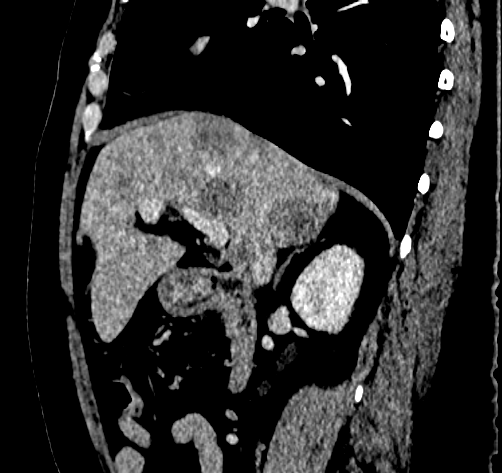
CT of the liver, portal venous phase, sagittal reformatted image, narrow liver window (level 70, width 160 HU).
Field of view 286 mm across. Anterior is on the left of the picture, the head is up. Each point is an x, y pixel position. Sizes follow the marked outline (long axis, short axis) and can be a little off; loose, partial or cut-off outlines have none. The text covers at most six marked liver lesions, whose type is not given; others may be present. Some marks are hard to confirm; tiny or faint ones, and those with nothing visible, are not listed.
FINDINGS: This plane shows at least five marked liver lesions. (1) Lobulated hypoattenuating mass lesion in the liver, subcapsular, 44 by 24 mm overall, at (216, 136). (2) 31 by 28 mm hypoattenuating lesion in the right liver lobe, abutting the liver capsule, at (297, 221). (3) Rounded hypoattenuating lesion, 28 by 27 mm, in the liver, at (223, 197). (4) Faintly hypoattenuating lesion in the liver, at (127, 179). Only its margin lies in this plane. (5) 12 by 11 mm rounded hypoattenuating, poorly enhancing lesion in the liver, at (241, 253). Lesion 1 measures about 60 HU against about 80 HU in the liver around it. Its outline is notched, as when neighboring lesions touch.
Summary: Multiple liver lesions, up to 4.4 cm here. All are hypoattenuating to the liver.